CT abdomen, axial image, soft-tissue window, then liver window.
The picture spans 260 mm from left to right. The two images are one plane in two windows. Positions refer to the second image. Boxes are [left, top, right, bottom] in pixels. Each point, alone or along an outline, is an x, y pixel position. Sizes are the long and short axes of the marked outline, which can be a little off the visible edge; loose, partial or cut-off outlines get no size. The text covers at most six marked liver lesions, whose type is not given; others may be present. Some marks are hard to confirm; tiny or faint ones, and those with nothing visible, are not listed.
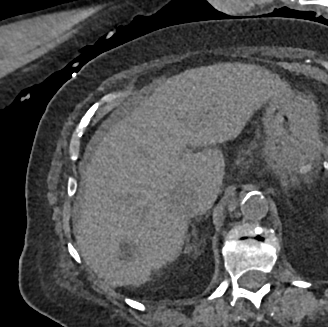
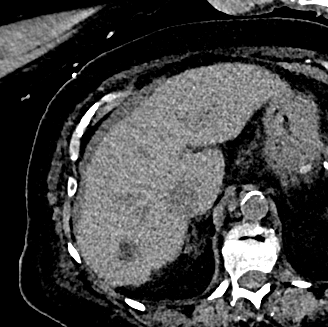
A hypoattenuating lesion is seen in the right hepatic lobe, posteriorly; it measures about 18 by 17 mm on this slice. It measures about 10 HU against about 50 HU in the liver around it. Its bounding box is [118, 241, 137, 262].